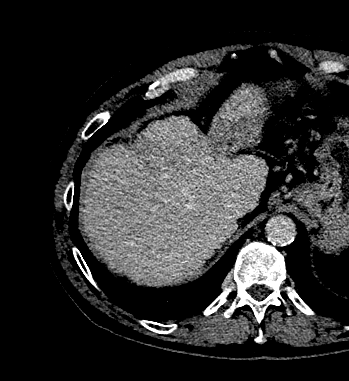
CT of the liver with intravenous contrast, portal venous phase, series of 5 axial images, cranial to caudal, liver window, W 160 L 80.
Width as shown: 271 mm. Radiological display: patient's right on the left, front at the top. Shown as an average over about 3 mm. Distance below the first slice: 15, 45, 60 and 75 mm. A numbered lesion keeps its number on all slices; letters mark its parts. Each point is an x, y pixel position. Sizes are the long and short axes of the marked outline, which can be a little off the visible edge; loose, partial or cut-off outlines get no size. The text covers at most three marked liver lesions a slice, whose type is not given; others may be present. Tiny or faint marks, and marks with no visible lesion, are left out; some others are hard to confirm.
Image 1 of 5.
No focal liver lesion is marked on this slice.
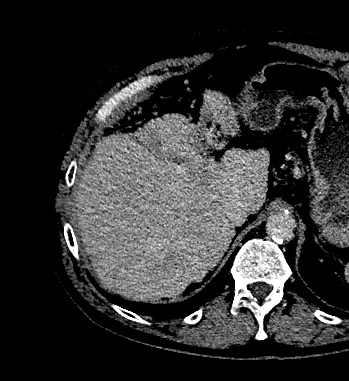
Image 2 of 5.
No marked lesion here.
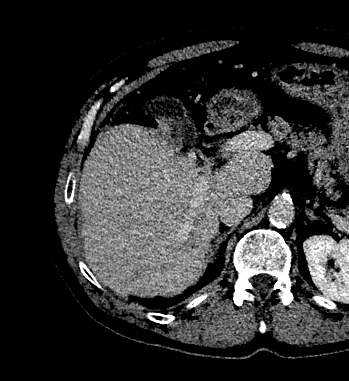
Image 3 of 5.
No focal liver lesion is marked on this slice.
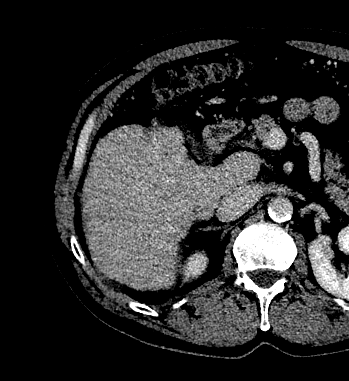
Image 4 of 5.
No focal liver lesion is marked on this slice.
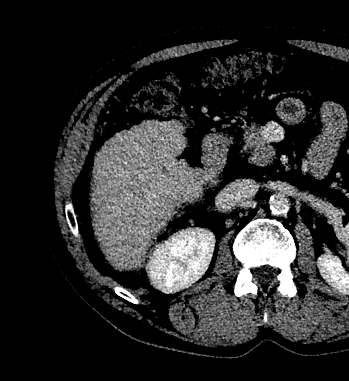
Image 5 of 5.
No liver lesion is outlined on this slice.
Summary: No liver lesion was marked on any slice.